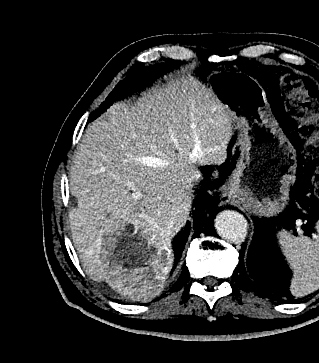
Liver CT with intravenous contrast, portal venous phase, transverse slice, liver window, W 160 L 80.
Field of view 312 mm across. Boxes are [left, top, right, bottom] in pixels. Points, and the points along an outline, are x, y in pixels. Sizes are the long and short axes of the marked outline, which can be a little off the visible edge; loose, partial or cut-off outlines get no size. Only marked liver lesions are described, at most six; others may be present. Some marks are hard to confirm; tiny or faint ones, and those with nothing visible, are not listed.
This slice shows two marked liver lesions. (1) 86 by 67 mm hypoattenuating mass in the right lobe, outline 124,215 134,215 143,220 154,229 158,233 163,243 164,249 169,256 169,261 166,265 164,280 160,289 146,300 140,300 134,297 126,296 106,279 102,269 102,260 100,257 102,237 112,228 115,221. (2) Hypoattenuating focal lesion, 10 by 8 mm, in the right hepatic lobe, outline 71,197 75,197 77,202 76,206 71,206 70,205 69,202. Lesion 1 measures about 75 HU against about 100 HU in the liver around it. It enhances unevenly, from about 40 to 110 HU.